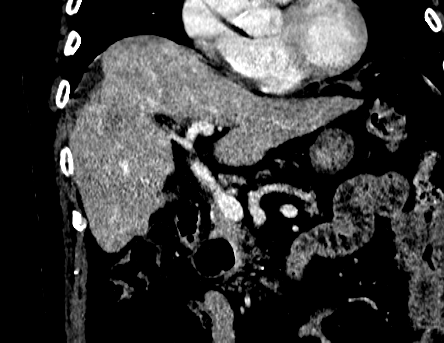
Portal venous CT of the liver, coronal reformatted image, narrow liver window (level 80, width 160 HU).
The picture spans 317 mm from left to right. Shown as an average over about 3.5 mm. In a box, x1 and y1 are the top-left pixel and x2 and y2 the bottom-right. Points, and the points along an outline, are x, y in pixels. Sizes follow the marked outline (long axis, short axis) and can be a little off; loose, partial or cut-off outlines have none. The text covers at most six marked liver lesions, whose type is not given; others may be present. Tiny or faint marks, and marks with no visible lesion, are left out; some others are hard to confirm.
A faintly hypoattenuating lesion is seen in the right hepatic lobe. It is hypoattenuating to the liver parenchyma by about 15 HU (75 versus 90 HU). It lies at (119, 118).